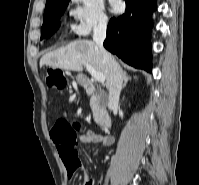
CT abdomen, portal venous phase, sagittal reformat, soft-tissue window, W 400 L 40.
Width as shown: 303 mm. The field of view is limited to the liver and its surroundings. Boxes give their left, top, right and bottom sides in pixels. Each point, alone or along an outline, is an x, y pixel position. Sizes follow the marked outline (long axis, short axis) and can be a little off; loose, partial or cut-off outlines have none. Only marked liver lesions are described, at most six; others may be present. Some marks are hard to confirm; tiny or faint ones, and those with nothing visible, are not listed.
Description: This plane shows at least two marked liver lesions. (1) Rounded hypoattenuating focal lesion, 2.3 x 2.0 cm, in the liver, within left=75, top=41, right=89, bottom=53. (2) Round hypoattenuating focal lesion, 1.4 x 1.2 cm, in the left liver lobe, within left=50, top=55, right=57, bottom=63. Lesion 1 is hypoattenuating to the liver parenchyma by about 35 HU (85 versus 120 HU).
Impression: Multiple liver lesions, up to 2.3 cm here.